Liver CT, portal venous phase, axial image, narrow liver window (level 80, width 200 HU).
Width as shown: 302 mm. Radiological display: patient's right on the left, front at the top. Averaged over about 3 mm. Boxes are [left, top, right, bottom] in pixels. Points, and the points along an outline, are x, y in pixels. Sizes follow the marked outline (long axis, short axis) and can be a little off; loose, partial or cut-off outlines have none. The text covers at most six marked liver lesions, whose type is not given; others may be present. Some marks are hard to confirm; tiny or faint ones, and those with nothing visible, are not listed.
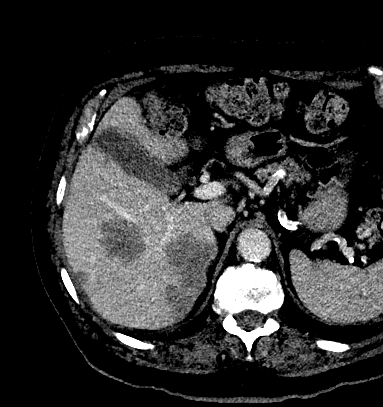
- Findings: This slice shows three marked areas, which belong to two liver lesions. (1a) Hypoattenuating, poorly enhancing part, 68 x 40 mm, mostly in the right hepatic lobe, abutting the liver capsule, within [165, 233, 215, 318]. (1b) Poorly enhancing, hypoattenuating part, 40 x 34 mm, in the right lobe, within [100, 218, 144, 264]. (2) Hypoattenuating focal lesion, in the right hepatic lobe, posteriorly, at (81, 276).
- Appearance: Part 1a is hypoattenuating to the liver parenchyma by about 40 HU (60 versus 100 HU).
- Impression: Multiple liver lesions in the right lobe, up to 6.8 cm here. All are hypoattenuating to the liver.